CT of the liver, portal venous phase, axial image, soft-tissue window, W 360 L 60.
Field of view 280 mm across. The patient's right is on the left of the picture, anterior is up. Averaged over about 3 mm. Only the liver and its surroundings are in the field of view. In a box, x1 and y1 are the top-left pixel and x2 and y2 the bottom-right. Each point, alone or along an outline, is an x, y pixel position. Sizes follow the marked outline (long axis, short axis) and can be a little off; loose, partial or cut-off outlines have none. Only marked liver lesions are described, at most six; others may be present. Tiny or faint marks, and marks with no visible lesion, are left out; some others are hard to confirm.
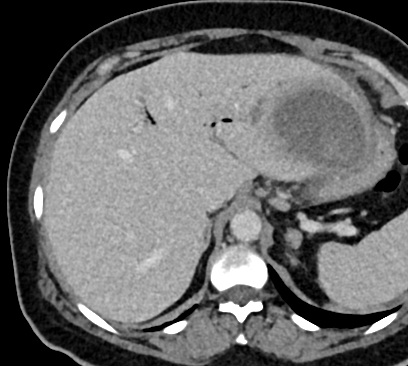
There is a hypoattenuating lesion in the left hepatic lobe, measuring about 88 by 57 mm. It measures about 45 HU against about 105 HU in the liver around it. It is partially enhancing, ranging from about 25 to 85 HU. Its outline runs through 317,78 337,84 347,94 348,103 360,114 370,136 370,156 366,163 355,171 339,172 299,157 291,150 285,139 278,138 269,132 268,115 266,113 255,123 250,119 251,109 267,99 279,83.